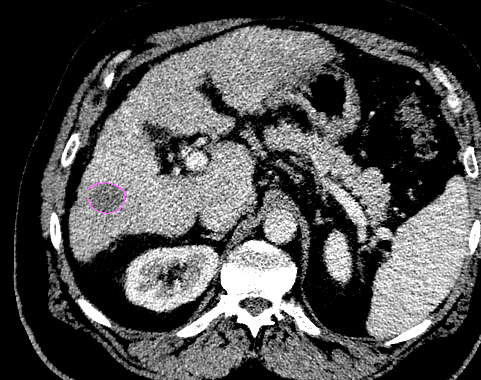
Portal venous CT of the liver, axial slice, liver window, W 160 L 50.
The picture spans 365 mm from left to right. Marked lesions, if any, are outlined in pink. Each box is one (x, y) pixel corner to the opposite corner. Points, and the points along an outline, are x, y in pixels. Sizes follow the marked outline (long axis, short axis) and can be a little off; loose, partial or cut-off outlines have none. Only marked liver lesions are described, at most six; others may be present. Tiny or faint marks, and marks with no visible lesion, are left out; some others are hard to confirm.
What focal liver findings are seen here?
A hypoattenuating lesion is seen in the right hepatic lobe; it measures about 2.8 x 2.2 cm on this slice.
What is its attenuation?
It measures about 45 HU against about 75 HU in the liver around it.